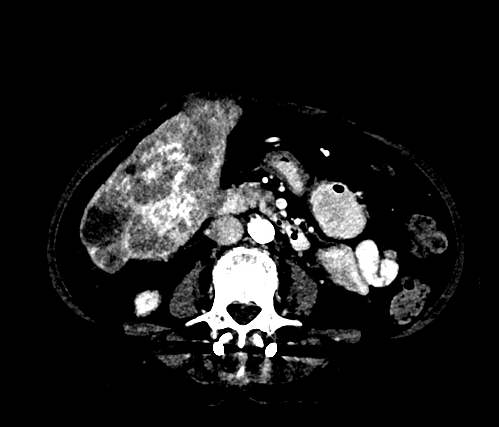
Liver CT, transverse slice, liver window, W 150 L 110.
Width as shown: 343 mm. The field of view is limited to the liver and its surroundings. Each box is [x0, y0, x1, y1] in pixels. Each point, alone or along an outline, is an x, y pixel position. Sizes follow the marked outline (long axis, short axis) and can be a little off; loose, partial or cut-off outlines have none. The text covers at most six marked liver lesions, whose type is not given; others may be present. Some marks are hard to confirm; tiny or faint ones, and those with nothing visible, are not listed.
This slice shows a heterogeneous mass mainly in the right lobe, about 13.5 x 6.9 cm. It is heterogeneous, ranging from about 40 to 180 HU. Location on the image: [82, 100, 221, 270].